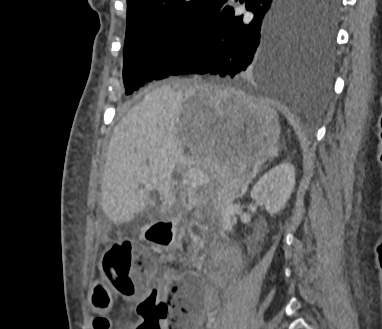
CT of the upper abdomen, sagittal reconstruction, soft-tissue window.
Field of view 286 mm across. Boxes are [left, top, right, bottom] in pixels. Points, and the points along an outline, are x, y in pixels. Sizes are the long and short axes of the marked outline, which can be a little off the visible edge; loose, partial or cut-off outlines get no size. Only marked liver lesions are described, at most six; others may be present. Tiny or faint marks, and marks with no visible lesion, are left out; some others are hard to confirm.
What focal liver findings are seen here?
There is a hypoattenuating mass mostly in the right hepatic lobe, measuring about 8.7 x 7.0 cm.
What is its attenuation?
It is hypoattenuating to the liver parenchyma by about 30 HU (45 versus 75 HU).
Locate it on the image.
Its edge follows 179,81 206,85 207,87 219,88 224,91 238,92 245,96 251,104 269,104 274,107 277,125 275,138 271,146 251,171 239,170 229,172 218,166 208,167 183,154 176,136 178,116 184,96 183,93 175,87.